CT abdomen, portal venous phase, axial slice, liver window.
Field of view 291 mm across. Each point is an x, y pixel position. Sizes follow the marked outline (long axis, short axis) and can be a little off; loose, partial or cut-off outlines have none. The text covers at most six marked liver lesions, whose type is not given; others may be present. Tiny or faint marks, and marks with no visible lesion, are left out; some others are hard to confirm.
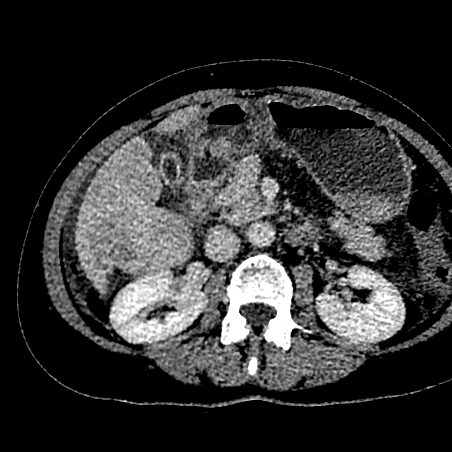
There is a mildly hypoattenuating focal lesion in the right hepatic lobe. It is larger on the slices above. It is hypoattenuating to the liver parenchyma by about 15 HU (70 versus 85 HU). It lies at (121, 245).